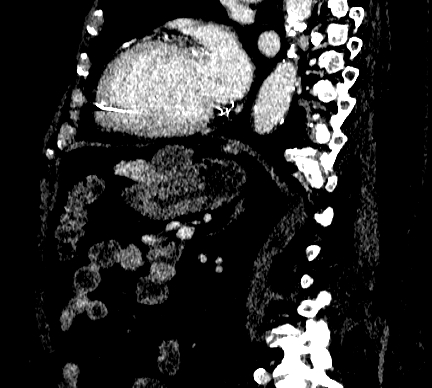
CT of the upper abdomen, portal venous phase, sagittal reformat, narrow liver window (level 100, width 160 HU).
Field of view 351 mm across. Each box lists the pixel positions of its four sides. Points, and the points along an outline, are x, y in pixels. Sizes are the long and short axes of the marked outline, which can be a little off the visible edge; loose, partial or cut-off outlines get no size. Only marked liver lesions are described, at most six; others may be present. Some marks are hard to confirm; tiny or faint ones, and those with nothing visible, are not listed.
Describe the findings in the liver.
There is a lesion in the left hepatic lobe, measuring about 38 x 29 mm.
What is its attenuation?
It enhances only in part, measuring from about 30 to 80 HU.
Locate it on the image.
Outline: (161, 145) (189, 145) (189, 152) (193, 153) (193, 155) (189, 156) (189, 161) (186, 163) (187, 169) (183, 171) (180, 176) (176, 176) (175, 179) (164, 179) (163, 176) (156, 176) (150, 171) (150, 159) (154, 159) (155, 155) (161, 152).